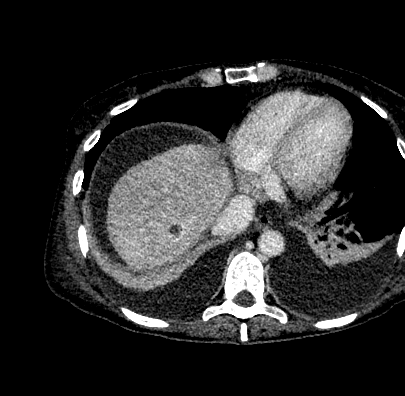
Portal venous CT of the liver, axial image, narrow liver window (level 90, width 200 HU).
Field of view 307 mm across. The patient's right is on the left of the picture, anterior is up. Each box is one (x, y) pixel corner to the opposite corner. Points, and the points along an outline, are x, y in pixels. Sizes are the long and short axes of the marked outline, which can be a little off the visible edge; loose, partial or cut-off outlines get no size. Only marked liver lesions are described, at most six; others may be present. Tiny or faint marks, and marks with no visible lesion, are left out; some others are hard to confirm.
There is a hypoattenuating lesion in the right lobe, measuring about 0.9 cm. It lies within (169, 225) to (180, 235).